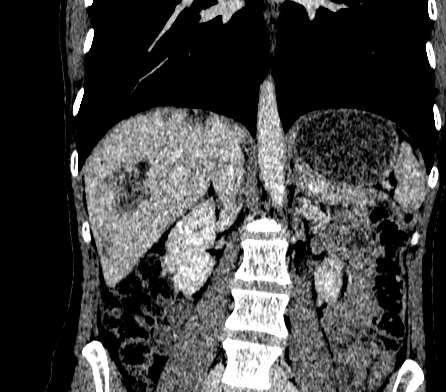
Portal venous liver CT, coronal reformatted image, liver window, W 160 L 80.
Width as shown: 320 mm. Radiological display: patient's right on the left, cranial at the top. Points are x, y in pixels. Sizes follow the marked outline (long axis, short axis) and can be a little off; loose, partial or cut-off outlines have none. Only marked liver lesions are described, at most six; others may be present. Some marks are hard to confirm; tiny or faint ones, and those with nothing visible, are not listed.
- Findings: There are three marked areas on this plane; they are parts of two liver lesions. (1) 4.2 x 3.3 cm hypoattenuating mass lesion in the right lobe, at (128, 188). (2a) Oval poorly enhancing, hypoattenuating part, 1.8 x 1.3 cm, in the liver, at (196, 118). (2b) Hypoattenuating part, in the right liver lobe, at (165, 114).
- Appearance: Lesion 1's attenuation is about 55 HU; the adjacent liver is about 100 HU. It enhances only in part, measuring from about 20 to 90 HU.
- Impression: Multiple liver lesions, up to 4.2 cm here. All are hypoattenuating to the liver.